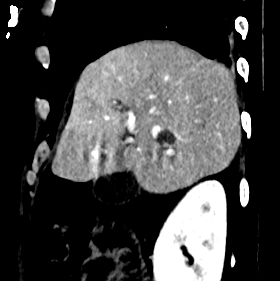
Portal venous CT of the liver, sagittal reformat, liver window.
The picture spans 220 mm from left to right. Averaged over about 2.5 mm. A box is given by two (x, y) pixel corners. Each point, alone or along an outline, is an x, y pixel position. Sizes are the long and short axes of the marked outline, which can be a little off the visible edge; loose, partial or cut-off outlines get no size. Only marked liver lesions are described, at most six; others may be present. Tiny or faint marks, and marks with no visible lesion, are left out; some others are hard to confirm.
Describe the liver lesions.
A hypoattenuating focal lesion is seen in the right hepatic lobe; it measures about 1.5 x 1.2 cm on this plane.
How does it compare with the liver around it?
It is hypoattenuating to the liver parenchyma by about 60 HU (60 versus 120 HU). It is well circumscribed.
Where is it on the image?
Its bounding box is (157, 130)-(174, 144).